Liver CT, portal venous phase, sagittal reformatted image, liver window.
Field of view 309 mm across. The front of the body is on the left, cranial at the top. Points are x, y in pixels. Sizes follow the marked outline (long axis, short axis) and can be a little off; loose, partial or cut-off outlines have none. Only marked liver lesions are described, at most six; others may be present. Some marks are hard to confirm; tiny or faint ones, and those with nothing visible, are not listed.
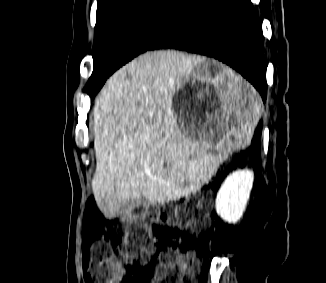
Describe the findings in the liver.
This plane shows a large lobulated hypoattenuating lesion in the right hepatic lobe.
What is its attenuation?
It measures about 65 HU against about 100 HU in the liver around it. It enhances only in part, measuring from about 35 to 90 HU. It may consist of adjoining lesions.
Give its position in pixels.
Position: (204, 112).